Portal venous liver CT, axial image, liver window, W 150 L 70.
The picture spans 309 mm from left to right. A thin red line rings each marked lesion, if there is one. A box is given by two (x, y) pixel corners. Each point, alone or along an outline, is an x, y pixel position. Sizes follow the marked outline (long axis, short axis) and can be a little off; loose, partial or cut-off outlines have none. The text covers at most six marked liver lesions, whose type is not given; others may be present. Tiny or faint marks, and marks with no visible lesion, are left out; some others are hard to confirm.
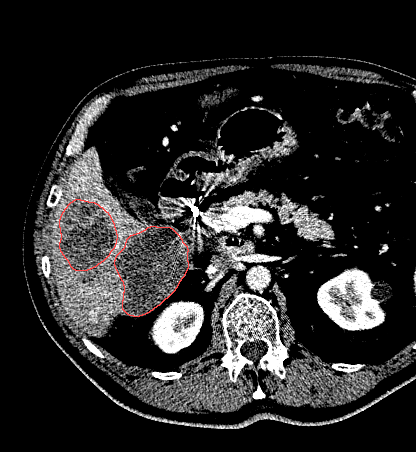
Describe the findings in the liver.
This slice shows two marked areas that join into one lesion outside it. (1a) Oval hypoattenuating, poorly enhancing part, 70 by 49 mm, mostly in the right hepatic lobe, at (153, 262). (1b) 52 by 43 mm hypoattenuating, poorly enhancing part in the right lobe, at (88, 235).
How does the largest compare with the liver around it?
Part 1a's attenuation is about 40 HU; the adjacent liver is about 80 HU.